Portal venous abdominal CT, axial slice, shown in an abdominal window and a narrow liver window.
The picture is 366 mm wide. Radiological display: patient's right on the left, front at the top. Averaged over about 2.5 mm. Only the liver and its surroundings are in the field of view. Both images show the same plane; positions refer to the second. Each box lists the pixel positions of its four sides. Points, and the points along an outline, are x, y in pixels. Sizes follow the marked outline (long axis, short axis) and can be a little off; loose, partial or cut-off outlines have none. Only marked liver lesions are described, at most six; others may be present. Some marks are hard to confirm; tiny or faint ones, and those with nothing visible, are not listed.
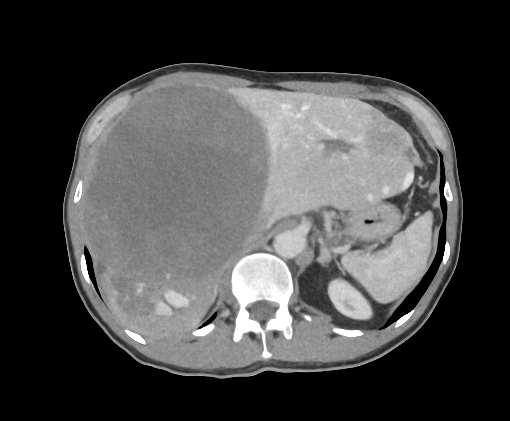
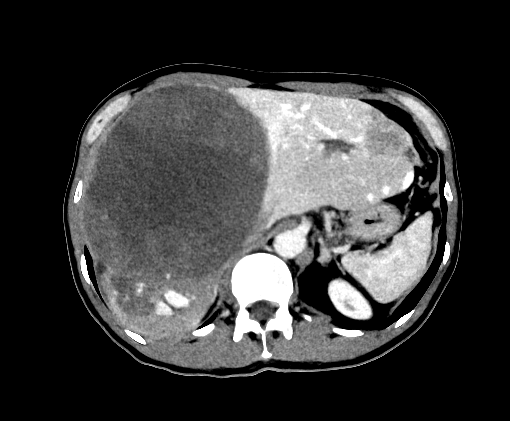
Description: Three marked liver lesions are seen on this slice. (1) Ovoid poorly enhancing, hypoattenuating mass lesion, 17.0 x 12.8 cm, in the liver, outline (171, 85) (214, 91) (253, 115) (264, 132) (268, 173) (260, 218) (244, 240) (241, 250) (222, 265) (215, 288) (191, 315) (166, 321) (119, 303) (119, 295) (109, 283) (87, 240) (83, 211) (85, 190) (96, 166) (98, 150) (114, 126) (132, 118) (143, 107) (150, 92). (2) Hypoattenuating lesion, 3.9 x 2.7 cm, in the left lobe, outline (375, 118) (383, 119) (403, 131) (406, 137) (406, 146) (412, 152) (411, 158) (408, 158) (403, 151) (372, 154) (367, 149) (365, 142) (366, 131). (3) Poorly enhancing, hypoattenuating lesion, in the left liver lobe, at (334, 145). Lesion 1 is hypoattenuating to the liver parenchyma by about 45 HU (40 versus 85 HU).
Summary: Multiple liver lesions in both lobes, up to 17.0 cm here. All are hypoattenuating to the liver.